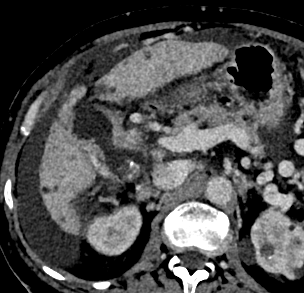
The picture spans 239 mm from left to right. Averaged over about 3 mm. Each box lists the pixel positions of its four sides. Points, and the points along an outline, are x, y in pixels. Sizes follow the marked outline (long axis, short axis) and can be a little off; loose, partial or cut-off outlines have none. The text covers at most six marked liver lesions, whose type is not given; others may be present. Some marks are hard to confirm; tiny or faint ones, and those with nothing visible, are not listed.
CT abdomen with intravenous contrast, portal venous phase, transverse slice, liver window.
{"findings": "At least two marked liver lesions are seen on this slice. (1) Hypoattenuating focal lesion, 0.5 cm, in the left liver lobe, outline (146, 52) (148, 52) (150, 55) (148, 58) (145, 55). (2) Hypoattenuating focal lesion, 0.3 cm, in the right lobe, within left=44, top=188, right=47, bottom=191. Both are too small to characterize.", "impression": "Multiple liver lesions in both lobes, up to 5 mm here."}